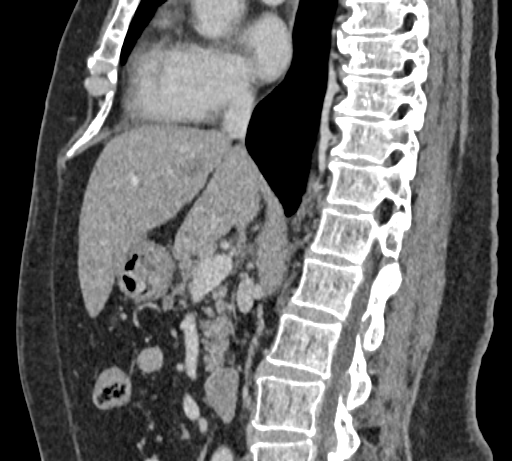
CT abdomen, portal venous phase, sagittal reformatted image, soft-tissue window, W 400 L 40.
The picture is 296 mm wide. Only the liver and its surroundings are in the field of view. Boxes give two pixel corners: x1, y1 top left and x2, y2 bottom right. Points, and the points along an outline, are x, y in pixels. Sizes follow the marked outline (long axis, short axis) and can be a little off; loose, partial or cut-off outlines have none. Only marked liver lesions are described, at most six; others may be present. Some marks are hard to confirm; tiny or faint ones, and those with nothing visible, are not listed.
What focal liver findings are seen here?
There is a poorly enhancing, hypoattenuating lesion in the left liver lobe, measuring about 1.4 x 1.1 cm.
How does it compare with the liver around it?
It is hypoattenuating to the liver parenchyma by about 30 HU (50 versus 80 HU).
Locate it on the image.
Its outline runs through 192,157 197,157 202,162 203,170 194,177 188,177 182,174 180,168 187,159 191,159.